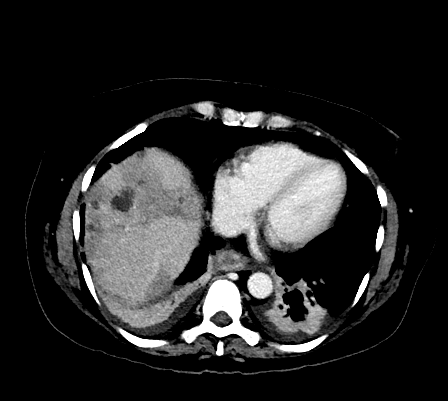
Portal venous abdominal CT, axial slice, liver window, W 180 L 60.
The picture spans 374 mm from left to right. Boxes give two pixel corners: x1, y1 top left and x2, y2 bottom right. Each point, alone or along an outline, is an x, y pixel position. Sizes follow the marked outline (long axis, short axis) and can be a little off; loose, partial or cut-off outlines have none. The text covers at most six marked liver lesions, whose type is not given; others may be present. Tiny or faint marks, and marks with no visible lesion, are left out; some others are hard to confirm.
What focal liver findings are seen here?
This slice shows at least four marked areas, which belong to at least three liver lesions. (1a) Hypoattenuating part, in the right hepatic lobe, at (123, 202). This slice passes near its upper end. (1b) Hypoattenuating part, in the right lobe, at (94, 226). It is larger on the slices below. (2) Hypoattenuating lesion, 0.7 cm, in the right lobe, outline 93,201 97,201 98,203 97,208 94,208 92,206 91,203. (3) 0.4 cm hypoattenuating lesion in the liver, outline 139,181 142,181 142,183 139,184 138,183. Lesions 2 and 3 are too small to characterize.
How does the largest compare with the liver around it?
Part 1a is hypoattenuating to the liver parenchyma by about 60 HU (10 versus 70 HU). Its margin is well defined.